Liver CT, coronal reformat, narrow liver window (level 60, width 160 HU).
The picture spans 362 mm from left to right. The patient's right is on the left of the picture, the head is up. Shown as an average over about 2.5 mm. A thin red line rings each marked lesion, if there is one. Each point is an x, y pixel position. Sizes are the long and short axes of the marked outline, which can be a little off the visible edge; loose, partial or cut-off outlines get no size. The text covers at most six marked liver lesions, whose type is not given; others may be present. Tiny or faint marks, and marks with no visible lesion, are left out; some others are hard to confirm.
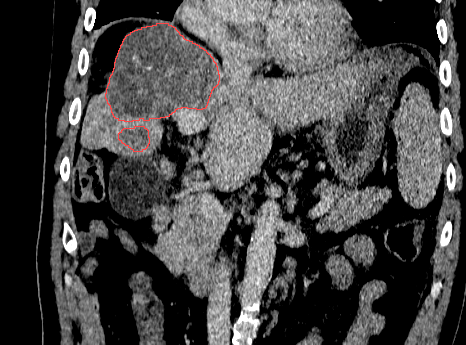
One marked liver lesion appears as two separate parts on this plane. (1a) Hypoattenuating part, 8.9 x 7.1 cm, mostly in the right hepatic lobe, abutting the liver capsule, at (157, 71). (1b) Hypoattenuating part, 2.4 x 1.9 cm, in the right liver lobe, at (137, 139). Part 1a measures about 40 HU against about 65 HU in the liver around it.